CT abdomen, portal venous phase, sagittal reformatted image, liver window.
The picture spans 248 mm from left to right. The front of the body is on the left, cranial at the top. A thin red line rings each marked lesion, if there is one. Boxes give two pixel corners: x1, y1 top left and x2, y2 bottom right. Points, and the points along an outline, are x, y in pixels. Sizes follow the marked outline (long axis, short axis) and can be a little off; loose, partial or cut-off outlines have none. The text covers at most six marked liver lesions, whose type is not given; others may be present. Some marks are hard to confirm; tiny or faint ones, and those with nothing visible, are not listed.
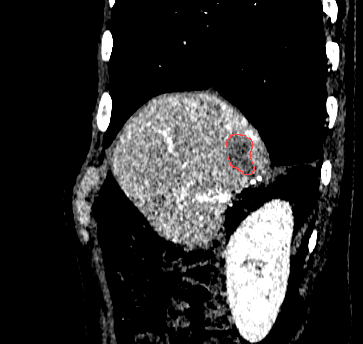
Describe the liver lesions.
A hypoattenuating lesion is seen in the right liver lobe, toward the back; it measures about 2.9 x 1.8 cm on this plane.
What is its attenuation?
It measures about 80 HU against about 115 HU in the liver around it.